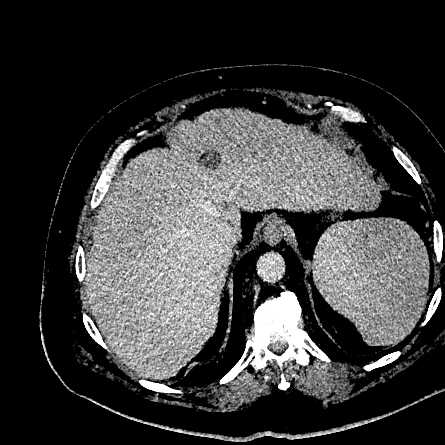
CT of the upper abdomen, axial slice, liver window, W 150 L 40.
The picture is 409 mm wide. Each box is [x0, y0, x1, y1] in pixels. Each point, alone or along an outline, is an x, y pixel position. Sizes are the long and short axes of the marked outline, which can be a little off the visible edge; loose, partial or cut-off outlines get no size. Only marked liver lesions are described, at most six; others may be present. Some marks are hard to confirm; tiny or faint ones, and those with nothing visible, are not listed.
On this image: A rounded focal lesion is seen in the liver; it measures about 21 by 20 mm on this slice. Its outline runs through 209,149 213,149 217,151 220,155 220,163 218,167 215,169 206,168 201,165 199,162 199,158 201,154.
Impression: Rounded focal lesion, 2.1 cm, in the liver.